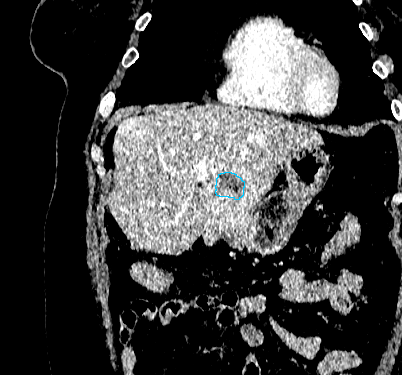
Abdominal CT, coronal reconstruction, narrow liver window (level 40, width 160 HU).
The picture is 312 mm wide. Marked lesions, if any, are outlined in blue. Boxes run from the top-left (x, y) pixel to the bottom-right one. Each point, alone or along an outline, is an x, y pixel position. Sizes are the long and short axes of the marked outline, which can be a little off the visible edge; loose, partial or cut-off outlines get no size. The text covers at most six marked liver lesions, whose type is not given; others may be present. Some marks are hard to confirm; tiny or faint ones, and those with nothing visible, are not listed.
Findings: This plane shows a hypoattenuating lesion in the left lobe, about 23 x 20 mm. It measures about 40 HU against about 85 HU in the liver around it. It is heterogeneous, ranging from about 5 to 80 HU.
Conclusion: Hypoattenuating lesion in the left lobe, up to 2.3 cm here.